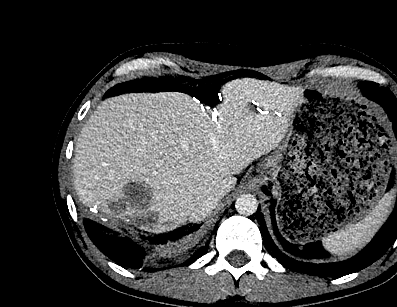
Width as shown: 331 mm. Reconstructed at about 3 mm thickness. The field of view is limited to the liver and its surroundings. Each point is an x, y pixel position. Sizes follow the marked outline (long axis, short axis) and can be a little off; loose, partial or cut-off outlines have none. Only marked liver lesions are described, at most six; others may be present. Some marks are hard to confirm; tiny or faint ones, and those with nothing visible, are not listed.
Abdominal CT, axial slice, liver window.
Findings: One marked liver lesion appears as two separate parts on this slice. (1a) 3.9 x 2.8 cm hypoattenuating part in the right lobe, posteriorly, at (136, 195). (1b) 2.0 x 1.2 cm ovoid hypoattenuating part in the right lobe, toward the back, at (149, 219). Part 1a's attenuation is about 50 HU; the adjacent liver is about 90 HU.